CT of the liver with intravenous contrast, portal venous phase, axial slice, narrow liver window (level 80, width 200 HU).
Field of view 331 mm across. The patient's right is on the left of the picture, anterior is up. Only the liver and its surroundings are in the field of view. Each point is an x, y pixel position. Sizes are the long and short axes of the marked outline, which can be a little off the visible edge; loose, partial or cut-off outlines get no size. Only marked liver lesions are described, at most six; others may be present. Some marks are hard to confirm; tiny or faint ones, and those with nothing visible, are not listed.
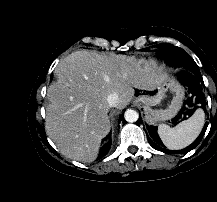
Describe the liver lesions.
There is a faintly hypoattenuating lesion in the left hepatic lobe, measuring about 8 mm.
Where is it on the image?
Position: (142, 65).